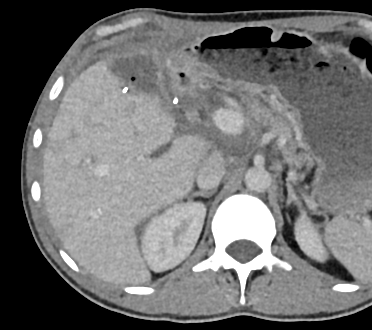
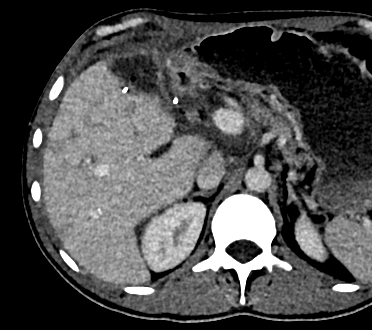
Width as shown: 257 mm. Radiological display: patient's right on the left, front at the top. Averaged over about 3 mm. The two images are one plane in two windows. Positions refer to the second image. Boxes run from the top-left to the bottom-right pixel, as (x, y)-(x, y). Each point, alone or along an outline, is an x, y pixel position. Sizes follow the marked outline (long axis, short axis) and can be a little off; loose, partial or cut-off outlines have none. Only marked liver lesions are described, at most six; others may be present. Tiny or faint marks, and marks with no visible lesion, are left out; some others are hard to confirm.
CT abdomen, portal venous phase, transverse slice, soft-tissue window, then liver window.
Findings: This slice shows a hypoattenuating lesion in the right lobe, about 0.4 cm. It is too small to characterize. Position: (71, 132)-(75, 137).
Conclusion: Hypoattenuating lesion in the right lobe, up to 4 mm here.